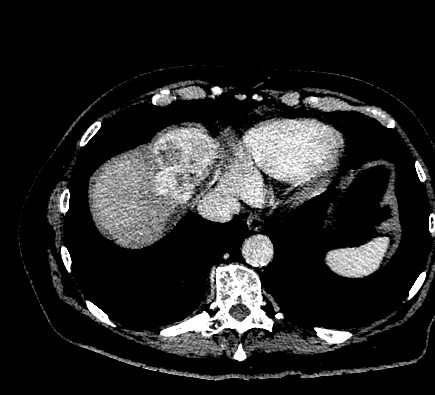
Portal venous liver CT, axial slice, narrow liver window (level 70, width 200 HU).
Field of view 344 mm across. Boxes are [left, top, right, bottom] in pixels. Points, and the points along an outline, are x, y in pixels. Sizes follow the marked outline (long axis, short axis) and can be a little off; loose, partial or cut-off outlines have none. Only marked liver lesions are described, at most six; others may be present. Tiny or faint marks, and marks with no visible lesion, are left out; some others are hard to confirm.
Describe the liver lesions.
A large hyperattenuating mass is seen in the liver. It is larger on the slices below.
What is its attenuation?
It measures about 110 HU against about 70 HU in the liver around it. It shows heterogeneous contrast enhancement, from about 60 to 140 HU.
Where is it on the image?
It lies at (188, 155).